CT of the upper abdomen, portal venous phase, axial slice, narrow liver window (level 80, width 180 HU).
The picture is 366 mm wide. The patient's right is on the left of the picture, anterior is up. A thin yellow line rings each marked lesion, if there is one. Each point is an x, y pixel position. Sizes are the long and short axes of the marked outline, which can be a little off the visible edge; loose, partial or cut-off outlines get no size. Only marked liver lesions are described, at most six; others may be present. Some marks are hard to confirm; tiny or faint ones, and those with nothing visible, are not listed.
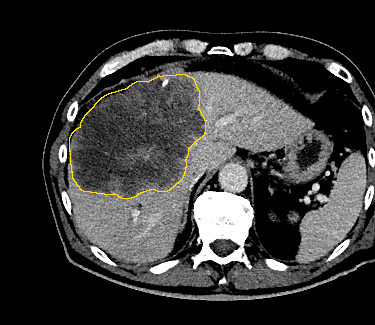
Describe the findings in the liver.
This slice shows an ovoid hypoattenuating mass lesion mostly in the right hepatic lobe, about 15.2 x 11.1 cm.
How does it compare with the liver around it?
Its attenuation is about 40 HU; the adjacent liver is about 90 HU. A markedly hyperattenuating focus of over 500 HU lies within it.